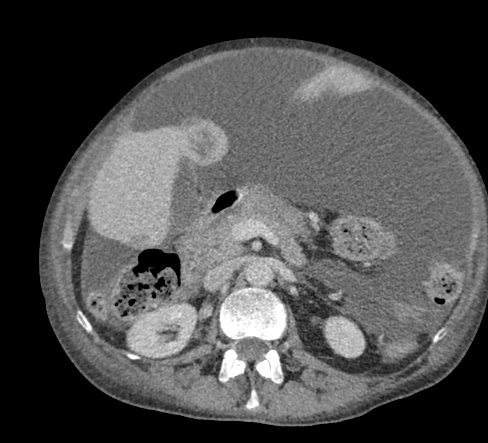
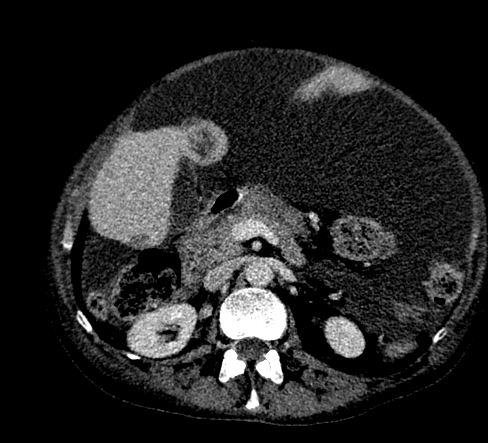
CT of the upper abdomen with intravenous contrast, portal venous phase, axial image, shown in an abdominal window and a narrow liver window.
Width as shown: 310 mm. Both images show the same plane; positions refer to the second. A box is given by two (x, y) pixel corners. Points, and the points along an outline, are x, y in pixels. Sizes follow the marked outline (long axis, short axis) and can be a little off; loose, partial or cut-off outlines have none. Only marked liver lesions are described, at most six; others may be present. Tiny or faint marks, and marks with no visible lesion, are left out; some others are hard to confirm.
Description: This slice shows two marked liver lesions. (1) Rounded poorly enhancing, hypoattenuating focal lesion in the left liver lobe, at (203, 143). This slice passes near its lower end. (2) 12 by 9 mm ovoid hypoattenuating focal lesion in the right lobe, outline (136, 234) (146, 235) (147, 240) (144, 245) (135, 246) (130, 243) (130, 238). Lesion 1's attenuation is about 55 HU; the adjacent liver is about 95 HU.
Summary: Multiple liver lesions in both lobes.